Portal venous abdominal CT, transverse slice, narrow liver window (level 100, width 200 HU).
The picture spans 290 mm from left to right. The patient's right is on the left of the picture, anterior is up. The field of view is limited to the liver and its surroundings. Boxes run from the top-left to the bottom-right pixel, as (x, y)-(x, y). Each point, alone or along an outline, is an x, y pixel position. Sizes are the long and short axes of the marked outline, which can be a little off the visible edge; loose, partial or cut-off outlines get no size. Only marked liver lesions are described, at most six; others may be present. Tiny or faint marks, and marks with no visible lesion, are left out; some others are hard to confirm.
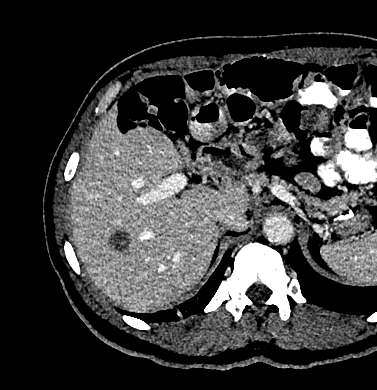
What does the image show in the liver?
Round poorly enhancing, hypoattenuating lesion in the right liver lobe, about 17 x 17 mm.
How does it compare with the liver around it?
Its attenuation is about 50 HU; the adjacent liver is about 115 HU. Its margin is well defined.
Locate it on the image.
Its outline runs through (119, 230) (125, 231) (129, 235) (130, 239) (128, 247) (123, 251) (119, 251) (112, 248) (109, 242) (110, 236) (114, 232).